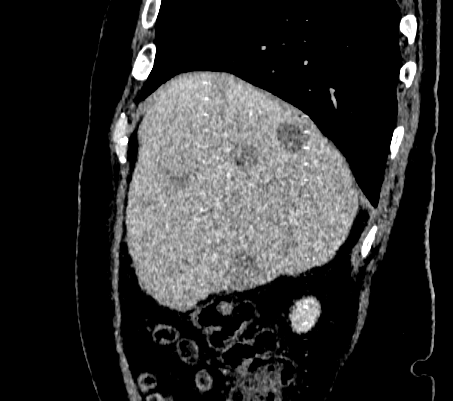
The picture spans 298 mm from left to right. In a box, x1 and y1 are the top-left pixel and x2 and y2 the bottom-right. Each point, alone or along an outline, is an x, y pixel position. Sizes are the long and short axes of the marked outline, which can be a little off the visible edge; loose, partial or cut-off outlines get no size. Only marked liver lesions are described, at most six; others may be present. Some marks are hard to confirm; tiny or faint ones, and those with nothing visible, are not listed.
CT of the upper abdomen, sagittal reconstruction, liver window, W 200 L 60.
This plane shows at least four marked liver lesions. (1) Round hypoattenuating lesion, 25 x 22 mm, in the right hepatic lobe, subcapsular, within x1=227 y1=252 x2=260 y2=288. (2) Round hypoattenuating lesion, 23 x 21 mm, in the right hepatic lobe, toward the back, within x1=277 y1=120 x2=308 y2=152. (3) Rounded hypoattenuating lesion, 20 x 18 mm, in the right lobe, within x1=228 y1=143 x2=257 y2=169. (4) Hypoattenuating lesion, in the right hepatic lobe, at (176, 179). Lesion 1's attenuation is about 60 HU; the adjacent liver is about 80 HU.